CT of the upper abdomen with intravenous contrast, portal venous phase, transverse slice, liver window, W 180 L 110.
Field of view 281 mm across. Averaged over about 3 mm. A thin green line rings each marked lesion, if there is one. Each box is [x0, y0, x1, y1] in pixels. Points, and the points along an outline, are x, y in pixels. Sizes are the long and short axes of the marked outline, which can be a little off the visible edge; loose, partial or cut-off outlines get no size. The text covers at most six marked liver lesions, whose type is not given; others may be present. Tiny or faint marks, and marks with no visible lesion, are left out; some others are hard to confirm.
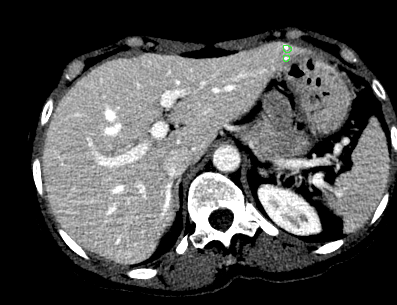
This slice shows two marked liver lesions. (1) Hyperattenuating lesion, 5 mm, in the left liver lobe, at (286, 48). (2) Hyperattenuating focal lesion, 4 mm, in the left hepatic lobe, at (286, 58). Both are too small to characterize.